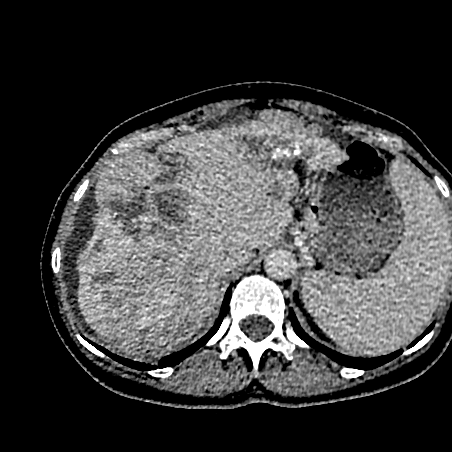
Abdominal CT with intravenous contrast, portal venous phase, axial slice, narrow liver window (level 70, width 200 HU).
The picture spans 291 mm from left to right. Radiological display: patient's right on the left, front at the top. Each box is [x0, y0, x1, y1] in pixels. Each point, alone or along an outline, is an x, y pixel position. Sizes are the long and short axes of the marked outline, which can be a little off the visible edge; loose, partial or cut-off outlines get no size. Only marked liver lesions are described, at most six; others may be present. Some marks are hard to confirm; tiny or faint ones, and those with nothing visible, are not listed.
Findings: There are four marked areas on this slice; they are parts of two liver lesions. (1a) Large lobulated hypoattenuating part mainly in the right lobe, at (163, 211). (2a) Lobulated part with heterogeneous contrast enhancement in the left lobe, at (277, 155). (1b) 15 by 10 mm oval hypoattenuating, poorly enhancing part in the right lobe, within [93, 271, 115, 286]. (2b) Rounded hypoattenuating part, 12 by 11 mm, in the liver, within [267, 181, 284, 199]. Part 1a's attenuation is about 60 HU; the adjacent liver is about 90 HU. It enhances only in part, measuring from about 25 to 100 HU. Its outline is notched, as when neighboring lesions touch.
IMPRESSION: Multiple liver lesions in both lobes.